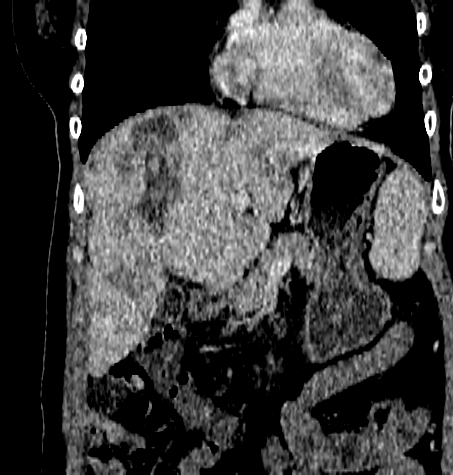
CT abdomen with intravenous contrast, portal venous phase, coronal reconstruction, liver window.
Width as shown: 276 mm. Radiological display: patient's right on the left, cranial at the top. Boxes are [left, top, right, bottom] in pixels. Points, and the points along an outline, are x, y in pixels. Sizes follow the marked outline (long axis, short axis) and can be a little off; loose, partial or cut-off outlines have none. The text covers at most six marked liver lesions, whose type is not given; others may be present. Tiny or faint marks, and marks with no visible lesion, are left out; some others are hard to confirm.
{"findings": "This plane shows four marked areas, which belong to three liver lesions. (1a) Hypoattenuating part, 80 by 38 mm overall, in the liver, within [118, 111, 187, 238]. (1b) Lobulated hypoattenuating part in the right hepatic lobe, 28 by 15 mm overall, within [110, 266, 154, 297]. (2) Lobulated hypoattenuating focal lesion, in the liver, at (272, 165). (3) Hypoattenuating lesion, in the left hepatic lobe, at (239, 126).", "appearance": "Part 1a's attenuation is about 50 HU; the adjacent liver is about 95 HU. It enhances only in part, measuring from about 20 to 90 HU. It could be a cluster of lesions or two adjacent lesions that have merged.", "impression": "Multiple liver lesions in both lobes, up to 8.0 cm here. All are hypoattenuating to the liver."}